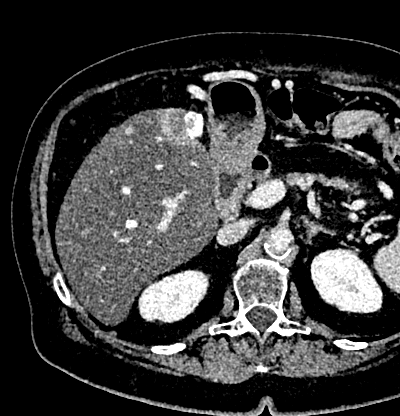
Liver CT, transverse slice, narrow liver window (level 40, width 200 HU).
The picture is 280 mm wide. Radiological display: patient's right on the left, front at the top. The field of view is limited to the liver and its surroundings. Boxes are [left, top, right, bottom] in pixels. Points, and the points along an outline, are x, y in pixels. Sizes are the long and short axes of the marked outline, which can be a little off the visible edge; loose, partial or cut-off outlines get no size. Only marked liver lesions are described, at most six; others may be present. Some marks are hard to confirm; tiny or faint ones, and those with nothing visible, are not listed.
On this image: Lesion in the liver, abutting the liver capsule. It contains markedly hyperattenuating material (over 300 HU) at (199, 116). Position: (178, 123).
Summary: Lesion in the liver on this slice.